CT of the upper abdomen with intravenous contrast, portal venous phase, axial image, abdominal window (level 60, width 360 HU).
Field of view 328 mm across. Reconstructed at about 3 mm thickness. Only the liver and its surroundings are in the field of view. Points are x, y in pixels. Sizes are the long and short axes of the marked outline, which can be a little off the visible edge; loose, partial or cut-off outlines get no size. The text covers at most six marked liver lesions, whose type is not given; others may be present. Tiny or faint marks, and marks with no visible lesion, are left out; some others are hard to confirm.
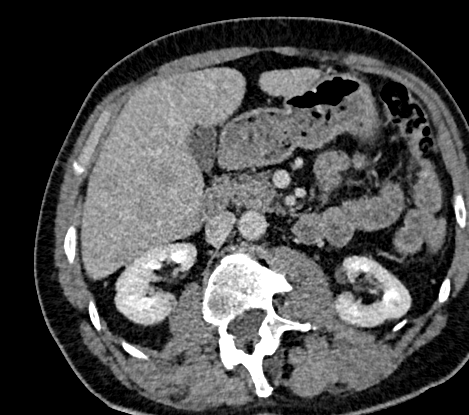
Findings: This slice shows a hypoattenuating lesion in the liver. Its attenuation is about 75 HU; the adjacent liver is about 105 HU. Location on the image: (161, 174).
IMPRESSION: Hypoattenuating lesion in the liver on this slice.